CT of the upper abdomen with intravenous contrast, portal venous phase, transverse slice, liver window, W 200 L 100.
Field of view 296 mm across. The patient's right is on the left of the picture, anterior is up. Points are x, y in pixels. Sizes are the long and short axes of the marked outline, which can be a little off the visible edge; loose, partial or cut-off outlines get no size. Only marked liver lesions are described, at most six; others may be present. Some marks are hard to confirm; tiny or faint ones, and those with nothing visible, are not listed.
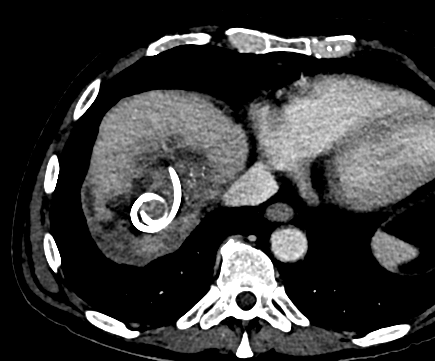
- Findings: There is a large heterogeneous lesion mainly in the right lobe.
- Appearance: It may consist of adjoining lesions. A markedly hyperattenuating focus of over 1000 HU lies within it.
- Position: (161, 171).
- Impression: Large heterogeneous lesion mainly in the right lobe.